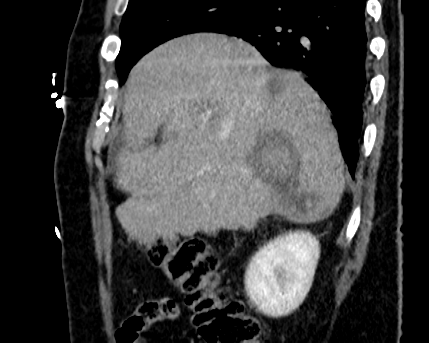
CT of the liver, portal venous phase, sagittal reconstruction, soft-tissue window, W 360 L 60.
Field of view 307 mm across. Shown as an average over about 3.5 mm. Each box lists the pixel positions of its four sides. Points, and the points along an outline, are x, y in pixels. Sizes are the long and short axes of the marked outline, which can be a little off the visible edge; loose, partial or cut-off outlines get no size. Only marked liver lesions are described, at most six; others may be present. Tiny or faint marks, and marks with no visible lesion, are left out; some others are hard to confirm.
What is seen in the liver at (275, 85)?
Ovoid hypoattenuating, poorly enhancing lesion in the right hepatic lobe, posteriorly. This plane passes near its edge. It measures about 40 HU against about 85 HU in the liver around it.
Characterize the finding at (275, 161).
Lobulated hypoattenuating lesion in the right liver lobe, about 7.1 x 3.7 cm overall. Its attenuation is about 45 HU; the adjacent liver is about 85 HU. It is partially enhancing, ranging from about 15 to 75 HU. It could be a cluster of lesions or two adjacent lesions that have merged.